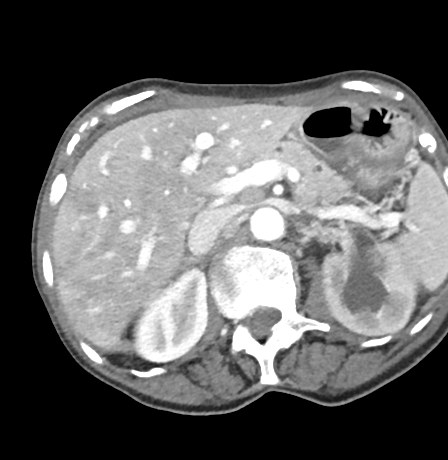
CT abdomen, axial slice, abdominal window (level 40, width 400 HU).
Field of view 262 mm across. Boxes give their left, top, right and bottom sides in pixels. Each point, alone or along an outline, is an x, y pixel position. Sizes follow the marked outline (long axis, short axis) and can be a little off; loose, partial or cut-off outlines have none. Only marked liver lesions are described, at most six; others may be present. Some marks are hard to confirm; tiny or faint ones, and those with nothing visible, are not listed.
Description: This slice shows a hypoattenuating lesion in the right lobe, about 16 x 12 mm. It measures about 105 HU against about 135 HU in the liver around it. Location on the image: left=73, top=192, right=96, bottom=212.
Conclusion: Hypoattenuating lesion in the right lobe, 1.6 cm on this slice.